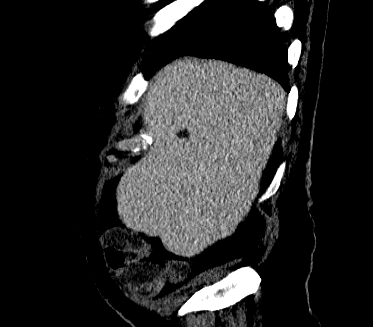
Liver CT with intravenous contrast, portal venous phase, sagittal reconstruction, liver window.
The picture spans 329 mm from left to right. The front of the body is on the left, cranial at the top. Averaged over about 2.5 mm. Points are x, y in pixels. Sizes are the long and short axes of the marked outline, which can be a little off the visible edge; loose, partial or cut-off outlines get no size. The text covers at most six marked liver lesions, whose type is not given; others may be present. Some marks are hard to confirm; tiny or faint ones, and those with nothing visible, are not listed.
Findings: Rounded hypoattenuating lesion in the right lobe, about 11 by 10 mm. Its attenuation is about 15 HU; the adjacent liver is about 95 HU. It is well circumscribed. Location on the image: (183, 134).
Conclusion: Rounded hypoattenuating lesion in the right lobe, 1.1 cm on this plane.